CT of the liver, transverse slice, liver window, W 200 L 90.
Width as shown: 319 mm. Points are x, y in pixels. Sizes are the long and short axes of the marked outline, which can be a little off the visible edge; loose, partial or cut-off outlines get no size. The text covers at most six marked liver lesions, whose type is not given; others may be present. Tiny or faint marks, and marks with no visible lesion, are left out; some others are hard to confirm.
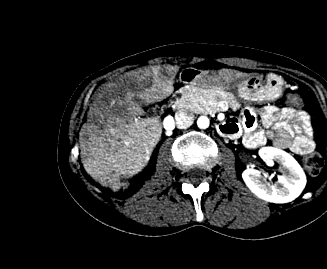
There is a large hypoattenuating lesion mostly in the right hepatic lobe. It lies at (117, 107).